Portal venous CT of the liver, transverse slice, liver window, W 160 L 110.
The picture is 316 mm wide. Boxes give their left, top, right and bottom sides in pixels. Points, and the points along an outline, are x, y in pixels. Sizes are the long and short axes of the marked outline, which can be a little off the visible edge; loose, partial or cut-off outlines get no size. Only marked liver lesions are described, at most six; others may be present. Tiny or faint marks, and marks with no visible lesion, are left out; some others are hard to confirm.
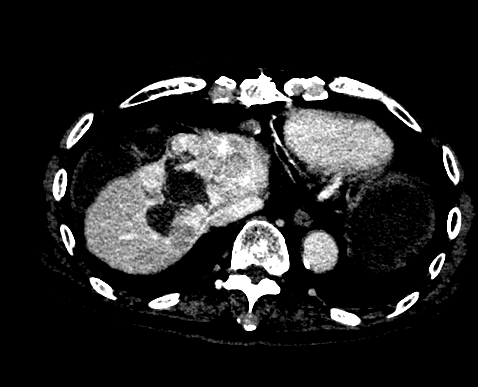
Description: Large hypoattenuating mass lesion mainly in the right lobe. Its attenuation is about 95 HU; the adjacent liver is about 135 HU. It is partially enhancing, ranging from about 25 to 160 HU. Its outline is notched, as when neighboring lesions touch. Location on the image: (184, 179).
Summary: Large hypoattenuating mass lesion mainly in the right lobe.